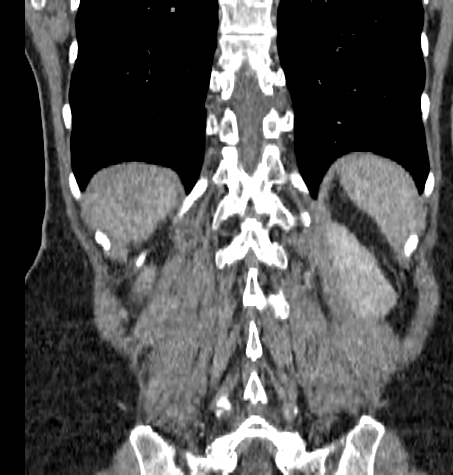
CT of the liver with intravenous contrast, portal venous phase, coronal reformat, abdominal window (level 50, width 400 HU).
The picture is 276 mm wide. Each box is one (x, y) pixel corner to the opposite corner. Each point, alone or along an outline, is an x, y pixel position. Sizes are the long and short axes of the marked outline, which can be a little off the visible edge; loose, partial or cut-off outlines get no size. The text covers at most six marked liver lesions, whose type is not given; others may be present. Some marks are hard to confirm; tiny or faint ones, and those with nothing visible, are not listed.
FINDINGS: There is a hypoattenuating focal lesion in the right hepatic lobe. It is hypoattenuating to the liver parenchyma by about 25 HU (55 versus 80 HU). It lies at (132, 204).
IMPRESSION: Hypoattenuating focal lesion in the right hepatic lobe on this plane.